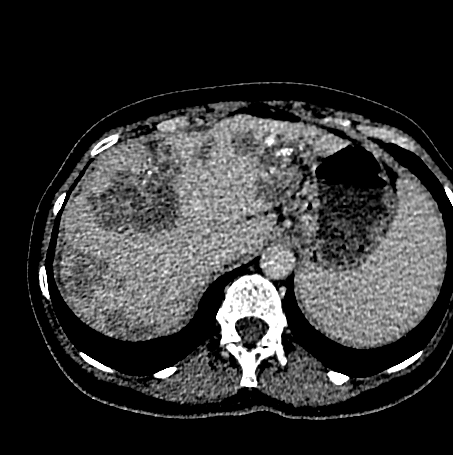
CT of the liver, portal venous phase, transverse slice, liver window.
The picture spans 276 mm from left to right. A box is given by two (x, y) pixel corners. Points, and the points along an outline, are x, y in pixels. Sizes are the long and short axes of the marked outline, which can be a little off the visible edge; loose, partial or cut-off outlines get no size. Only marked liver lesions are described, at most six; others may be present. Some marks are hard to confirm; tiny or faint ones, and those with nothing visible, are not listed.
There are five marked areas on this slice; they are parts of four liver lesions. (1a) Lobulated hypoattenuating part mostly in the right hepatic lobe, 66 by 48 mm overall, outline (153, 143) (170, 146) (182, 160) (182, 165) (173, 182) (179, 206) (179, 214) (174, 225) (170, 229) (156, 233) (115, 232) (101, 228) (84, 201) (85, 194) (103, 190) (110, 184) (116, 172) (120, 170) (145, 166) (149, 158) (148, 148). (2) Lobulated hypoattenuating lesion mostly in the left hepatic lobe, at (275, 181). (1b) 32 by 31 mm round hypoattenuating part in the right hepatic lobe, outline (70, 250) (83, 251) (101, 258) (106, 261) (109, 266) (107, 280) (89, 299) (81, 300) (70, 297) (63, 290) (62, 280) (68, 270) (69, 264) (66, 254). (3) Poorly enhancing, hypoattenuating focal lesion, 14 by 11 mm, in the right liver lobe, outline (114, 310) (123, 314) (125, 323) (113, 327) (105, 323) (104, 316) (108, 312). (4) Hypoattenuating focal lesion in the right hepatic lobe, at (142, 328). This slice passes near its upper end. Part 1a is hypoattenuating to the liver parenchyma by about 40 HU (50 versus 90 HU). It is partially enhancing, ranging from about 25 to 85 HU. It may consist of adjoining lesions.